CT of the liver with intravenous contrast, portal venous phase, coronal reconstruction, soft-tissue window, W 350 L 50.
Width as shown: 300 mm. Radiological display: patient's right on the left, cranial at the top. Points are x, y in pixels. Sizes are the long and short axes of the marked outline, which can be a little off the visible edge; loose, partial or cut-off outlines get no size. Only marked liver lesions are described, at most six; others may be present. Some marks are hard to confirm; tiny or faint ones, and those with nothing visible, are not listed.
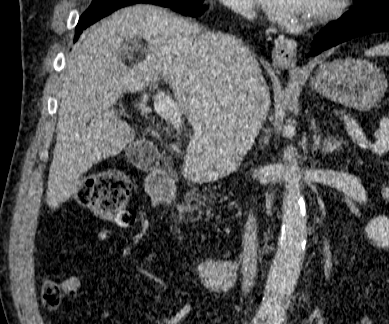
Findings: There is a round hypoattenuating lesion in the right liver lobe, measuring about 2.6 x 2.4 cm. It measures about 15 HU against about 75 HU in the liver around it. It is heterogeneous, ranging from about -40 to 45 HU. It is well defined.
Impression: Round hypoattenuating lesion in the right liver lobe, 2.6 cm on this plane.